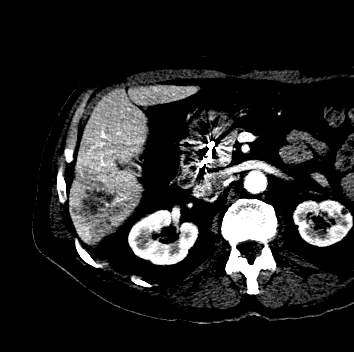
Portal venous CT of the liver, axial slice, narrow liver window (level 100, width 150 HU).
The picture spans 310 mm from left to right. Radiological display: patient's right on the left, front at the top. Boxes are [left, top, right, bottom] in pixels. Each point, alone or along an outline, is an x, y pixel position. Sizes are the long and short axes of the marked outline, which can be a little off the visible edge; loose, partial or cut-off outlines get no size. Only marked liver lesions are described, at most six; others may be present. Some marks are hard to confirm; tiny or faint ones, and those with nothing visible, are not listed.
This slice shows a lobulated hypoattenuating lesion in the right lobe. It is hypoattenuating to the liver parenchyma by about 35 HU (80 versus 115 HU). It shows heterogeneous contrast enhancement, from about 45 to 110 HU. It may consist of adjoining lesions. It lies at (98, 202).